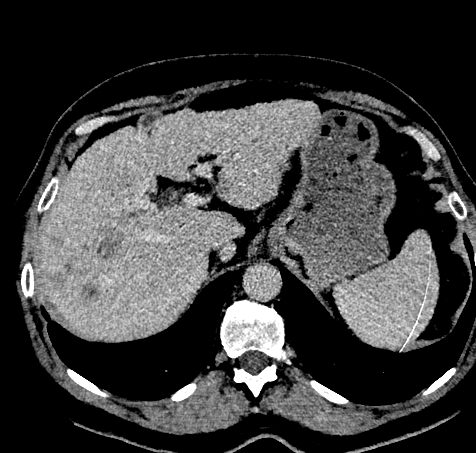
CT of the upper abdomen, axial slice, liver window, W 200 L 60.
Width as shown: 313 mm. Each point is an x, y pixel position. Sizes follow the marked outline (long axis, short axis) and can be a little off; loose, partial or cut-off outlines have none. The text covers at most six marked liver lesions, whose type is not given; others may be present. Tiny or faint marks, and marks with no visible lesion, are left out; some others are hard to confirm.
FINDINGS: There are at least three marked areas on this slice; they are parts of at least two liver lesions. (1) 2.2 x 1.8 cm hypoattenuating focal lesion in the right lobe, at (108, 242). (2a) Rounded hypoattenuating part, in the right hepatic lobe, posteriorly, at (90, 291). This slice passes near its lower end. (2b) Hypoattenuating part in the right liver lobe, at (58, 278). This slice passes near its lower end. Lesion 1 is hypoattenuating to the liver parenchyma by about 25 HU (60 versus 85 HU).
Summary: Multiple liver lesions in the right lobe. All are hypoattenuating to the liver.